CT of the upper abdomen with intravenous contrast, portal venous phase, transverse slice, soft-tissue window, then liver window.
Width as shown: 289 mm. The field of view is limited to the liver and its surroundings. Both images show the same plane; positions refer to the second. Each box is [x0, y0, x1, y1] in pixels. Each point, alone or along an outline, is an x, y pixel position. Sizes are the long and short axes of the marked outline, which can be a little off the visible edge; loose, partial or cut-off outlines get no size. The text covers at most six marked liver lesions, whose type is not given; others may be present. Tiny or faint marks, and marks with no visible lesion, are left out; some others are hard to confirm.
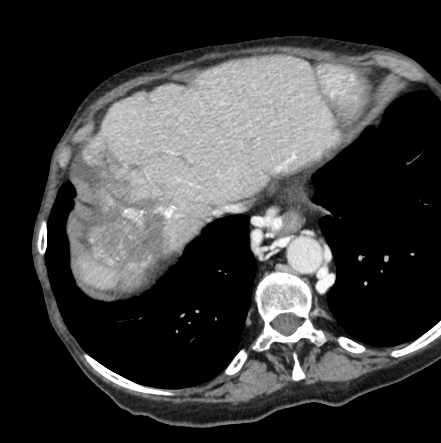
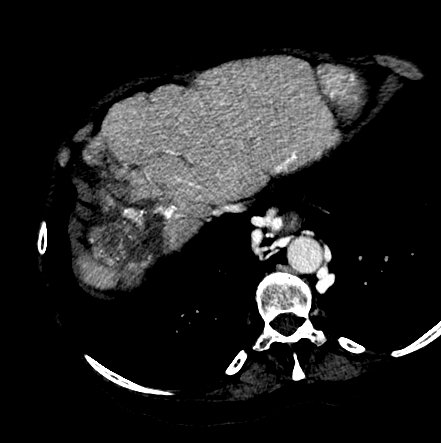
- Findings: A hypoattenuating mass lesion is seen in the right hepatic lobe.
- Appearance: It measures about 75 HU against about 115 HU in the liver around it. It shows heterogeneous contrast enhancement, from about 40 to 115 HU.
- Position: (117, 242).
- Impression: Hypoattenuating mass lesion in the right hepatic lobe on this slice.